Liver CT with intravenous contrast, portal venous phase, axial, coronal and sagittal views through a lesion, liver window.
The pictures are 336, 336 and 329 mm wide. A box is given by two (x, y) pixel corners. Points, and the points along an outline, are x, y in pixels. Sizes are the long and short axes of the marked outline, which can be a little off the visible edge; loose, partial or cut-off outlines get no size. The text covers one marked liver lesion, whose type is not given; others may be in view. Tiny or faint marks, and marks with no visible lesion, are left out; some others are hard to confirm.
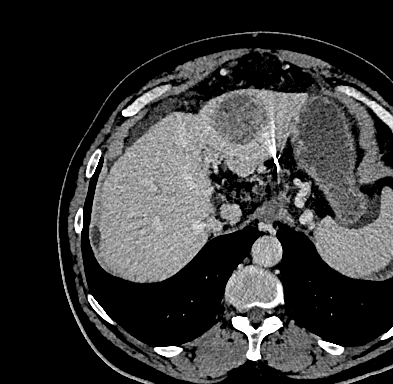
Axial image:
Round hypoattenuating, poorly enhancing lesion in the left lobe, about 50 by 44 mm. Its attenuation is about 45 HU; the adjacent liver is about 85 HU. Outline: (236, 93) (244, 93) (253, 97) (264, 106) (267, 112) (267, 121) (265, 125) (250, 141) (242, 144) (237, 144) (229, 141) (220, 135) (211, 124) (211, 116) (219, 102) (224, 97).
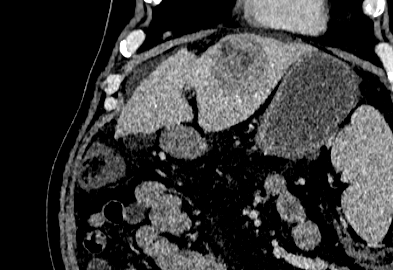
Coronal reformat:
52 by 50 mm. Outline: (236, 35) (247, 35) (253, 37) (260, 43) (267, 58) (265, 74) (262, 81) (257, 89) (248, 94) (233, 93) (232, 91) (229, 91) (223, 88) (216, 80) (210, 70) (213, 56) (216, 52) (219, 43) (227, 39) (228, 37).
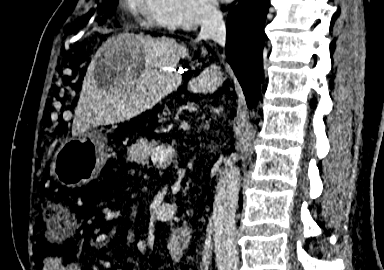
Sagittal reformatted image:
54 by 43 mm. Its outline runs through (119, 35) (131, 35) (137, 37) (142, 44) (144, 50) (144, 68) (138, 78) (135, 87) (128, 94) (121, 94) (117, 93) (116, 91) (108, 91) (100, 88) (96, 83) (93, 74) (93, 63) (95, 57) (106, 42) (112, 39) (113, 37).
IMPRESSION: The lesion is 5.1 x 4.5 x 5.2 cm in extent (transverse x anteroposterior x craniocaudal), about 56 mL.